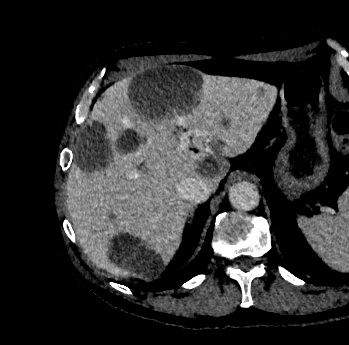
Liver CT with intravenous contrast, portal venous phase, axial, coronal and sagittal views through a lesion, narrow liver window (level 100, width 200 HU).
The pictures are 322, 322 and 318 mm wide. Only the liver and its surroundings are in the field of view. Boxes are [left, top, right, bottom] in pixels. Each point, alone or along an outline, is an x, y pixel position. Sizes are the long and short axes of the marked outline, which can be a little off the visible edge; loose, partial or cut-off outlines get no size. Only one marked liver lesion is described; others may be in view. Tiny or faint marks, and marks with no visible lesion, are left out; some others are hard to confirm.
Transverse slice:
This slice shows a lobulated hypoattenuating, poorly enhancing mass in the liver, about 3.8 x 2.7 cm overall. It is hypoattenuating to the liver parenchyma by about 45 HU (60 versus 105 HU). It may consist of adjoining lesions. Its outline runs through 214,139 219,139 223,141 224,143 219,155 225,163 225,169 222,174 217,177 206,178 203,177 196,171 196,161 202,159 206,156 211,155 213,153 209,146 209,143.
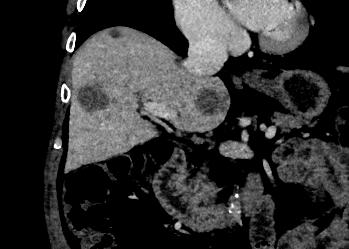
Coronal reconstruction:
3.0 x 2.6 cm. Outline: 204,88 212,88 222,92 226,99 224,110 215,114 204,114 198,110 195,103 195,98 198,92.
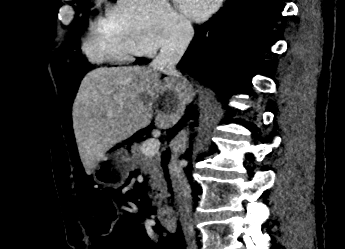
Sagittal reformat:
3.8 x 2.5 cm overall. Its outline runs through 167,88 173,89 177,93 178,96 179,107 176,112 172,114 164,114 158,111 152,102 144,104 140,100 140,94 142,92 146,92 152,97 154,97 163,89.
Conclusion: The lesion spans 30 mm transverse, 38 mm anteroposterior and 25 mm craniocaudal, volume about 11 mL.